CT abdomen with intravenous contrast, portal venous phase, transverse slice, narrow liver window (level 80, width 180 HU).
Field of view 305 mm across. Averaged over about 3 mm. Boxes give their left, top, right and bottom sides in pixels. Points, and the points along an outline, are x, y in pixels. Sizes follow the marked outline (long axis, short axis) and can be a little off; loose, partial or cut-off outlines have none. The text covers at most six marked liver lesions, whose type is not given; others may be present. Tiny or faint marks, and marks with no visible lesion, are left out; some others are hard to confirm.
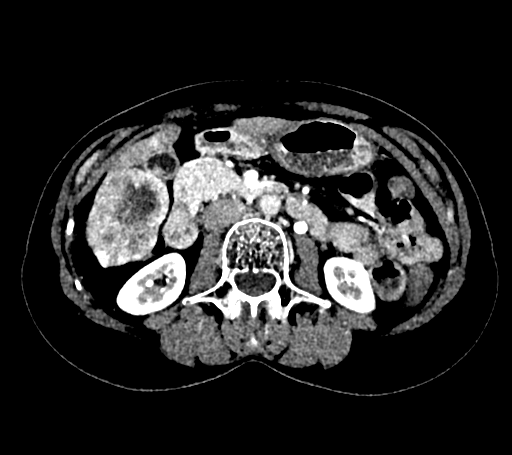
Description: A mass with heterogeneous contrast enhancement is seen in the right lobe. It enhances only in part, measuring from about 35 to 135 HU. Position: (129, 210).
IMPRESSION: Mass with heterogeneous contrast enhancement in the right lobe.